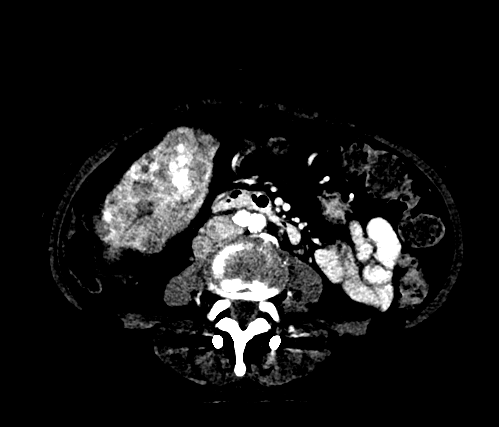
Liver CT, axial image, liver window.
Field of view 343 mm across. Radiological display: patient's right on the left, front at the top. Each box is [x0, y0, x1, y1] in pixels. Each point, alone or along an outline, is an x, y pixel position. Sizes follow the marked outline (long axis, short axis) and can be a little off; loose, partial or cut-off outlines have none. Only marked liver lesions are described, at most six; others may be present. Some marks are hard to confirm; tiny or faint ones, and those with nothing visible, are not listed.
Description: A large ovoid lesion is seen mainly in the right lobe, abutting the liver capsule. It is larger on the slices above. Its attenuation is heterogeneous. Position: (160, 196).
Impression: Large ovoid lesion mainly in the right lobe.